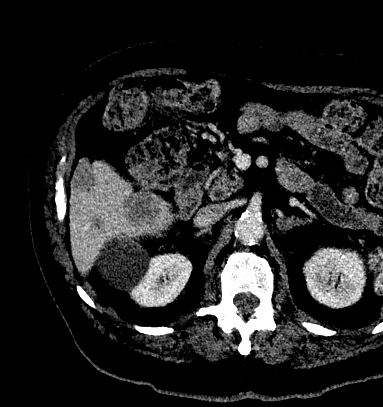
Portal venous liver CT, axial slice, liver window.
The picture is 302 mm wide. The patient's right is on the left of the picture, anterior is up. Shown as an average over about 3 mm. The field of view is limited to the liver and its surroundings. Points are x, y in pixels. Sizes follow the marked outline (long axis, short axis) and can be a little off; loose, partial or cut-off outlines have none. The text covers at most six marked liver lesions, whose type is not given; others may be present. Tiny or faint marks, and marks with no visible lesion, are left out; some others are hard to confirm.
- Findings: Three marked liver lesions are seen on this slice. (1) Round poorly enhancing, hypoattenuating mass lesion, in the right liver lobe, at (143, 208). This slice passes near its lower end. (2) 2.0 x 1.8 cm rounded poorly enhancing, hypoattenuating lesion in the right hepatic lobe, at (85, 179). (3) Poorly enhancing, hypoattenuating lesion in the right hepatic lobe, at (96, 223). This slice passes near its upper end.
- Appearance: Lesion 1 is hypoattenuating to the liver parenchyma by about 30 HU (60 versus 90 HU).
- Impression: Three liver lesions in the right lobe on this slice. All are hypoattenuating to the liver.